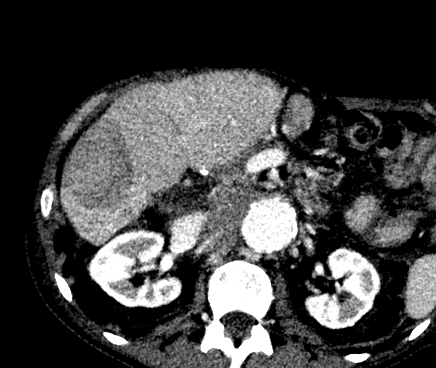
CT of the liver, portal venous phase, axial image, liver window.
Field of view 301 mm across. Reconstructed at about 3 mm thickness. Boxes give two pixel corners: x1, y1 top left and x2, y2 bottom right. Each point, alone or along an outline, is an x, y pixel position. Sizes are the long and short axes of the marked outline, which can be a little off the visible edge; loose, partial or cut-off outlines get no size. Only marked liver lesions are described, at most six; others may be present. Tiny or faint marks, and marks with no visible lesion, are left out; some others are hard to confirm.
FINDINGS: This slice shows a hypoattenuating lesion in the right hepatic lobe, about 59 by 47 mm. It measures about 90 HU against about 110 HU in the liver around it. It lies within x1=65 y1=125 x2=132 y2=207.
Impression: Hypoattenuating lesion in the right hepatic lobe, up to 5.9 cm here.